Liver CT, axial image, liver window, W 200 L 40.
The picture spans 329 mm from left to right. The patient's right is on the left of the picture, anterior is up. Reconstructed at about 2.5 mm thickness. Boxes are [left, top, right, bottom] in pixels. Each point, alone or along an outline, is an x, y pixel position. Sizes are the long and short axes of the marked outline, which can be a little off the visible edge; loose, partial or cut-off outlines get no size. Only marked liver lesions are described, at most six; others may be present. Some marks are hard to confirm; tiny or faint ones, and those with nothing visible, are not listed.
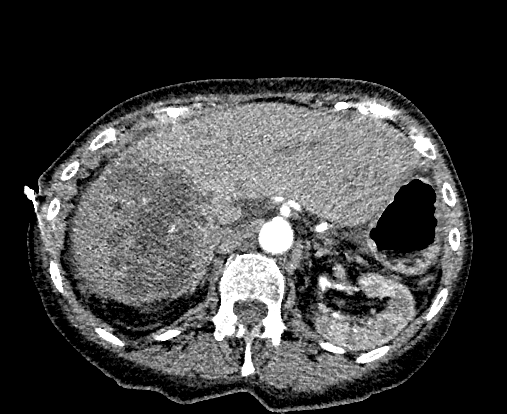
{"findings": "This slice shows a mass mainly in the right lobe, about 95 x 62 mm.", "position": "It lies within [105, 153, 209, 298].", "impression": "Mass mainly in the right lobe, 9.5 cm on this slice."}